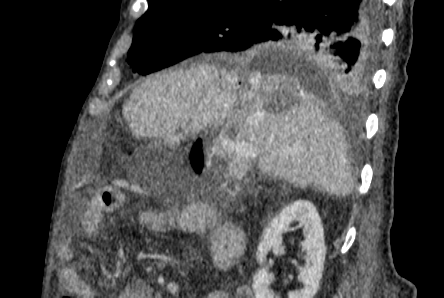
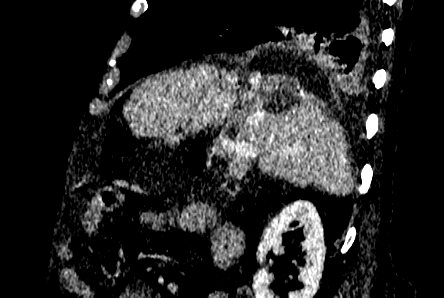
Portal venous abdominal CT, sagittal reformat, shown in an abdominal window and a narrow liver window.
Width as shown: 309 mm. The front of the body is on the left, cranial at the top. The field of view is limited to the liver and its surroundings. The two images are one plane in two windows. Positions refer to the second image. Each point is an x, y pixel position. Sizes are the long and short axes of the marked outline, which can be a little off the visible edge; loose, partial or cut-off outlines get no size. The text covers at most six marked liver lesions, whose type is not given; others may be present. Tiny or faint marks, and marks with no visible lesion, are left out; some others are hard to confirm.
FINDINGS: There is a rounded hypoattenuating lesion in the right lobe, measuring about 33 by 28 mm. It is hypoattenuating to the liver parenchyma by about 40 HU (60 versus 100 HU). It is partially enhancing, ranging from about 25 to 100 HU.
IMPRESSION: Rounded hypoattenuating lesion in the right lobe, up to 3.3 cm here.